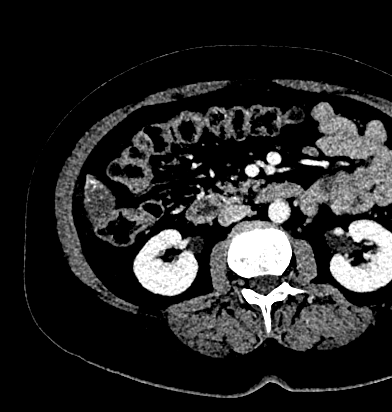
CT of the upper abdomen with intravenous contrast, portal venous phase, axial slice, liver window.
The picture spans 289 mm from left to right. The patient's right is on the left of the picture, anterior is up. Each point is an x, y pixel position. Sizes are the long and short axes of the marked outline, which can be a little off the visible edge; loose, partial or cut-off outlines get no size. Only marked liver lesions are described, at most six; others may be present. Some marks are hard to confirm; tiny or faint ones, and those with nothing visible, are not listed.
On this image: This slice shows a rounded focal lesion in the right lobe, about 26 by 23 mm. It is partially enhancing, ranging from about 20 to 65 HU.
Conclusion: Rounded focal lesion in the right lobe, up to 2.6 cm here.